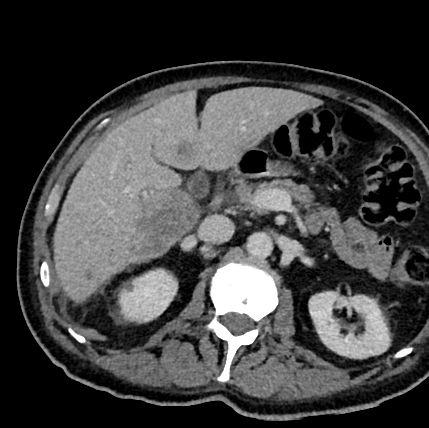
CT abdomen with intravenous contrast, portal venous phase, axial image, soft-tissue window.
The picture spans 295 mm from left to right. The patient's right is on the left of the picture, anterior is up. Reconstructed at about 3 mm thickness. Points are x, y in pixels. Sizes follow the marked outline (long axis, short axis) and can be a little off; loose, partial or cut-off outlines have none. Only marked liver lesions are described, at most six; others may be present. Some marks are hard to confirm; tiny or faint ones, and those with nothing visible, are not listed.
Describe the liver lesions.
This slice shows three marked liver lesions. (1) 55 by 34 mm oval hypoattenuating, poorly enhancing lesion mostly in the right hepatic lobe, abutting the liver capsule, at (164, 219). (2) Hypoattenuating lesion, 16 by 13 mm, in the liver, at (186, 151). (3) 6 mm hypoattenuating focal lesion in the right hepatic lobe, toward the back, at (89, 275). Lesion 3 is too small to characterize.
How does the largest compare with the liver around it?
Lesion 1 is hypoattenuating to the liver parenchyma by about 40 HU (55 versus 95 HU).